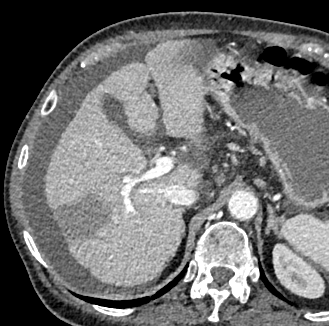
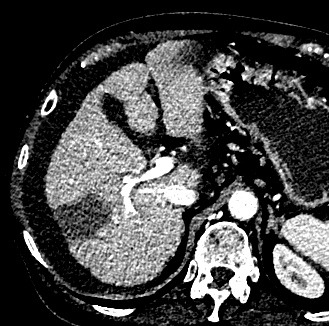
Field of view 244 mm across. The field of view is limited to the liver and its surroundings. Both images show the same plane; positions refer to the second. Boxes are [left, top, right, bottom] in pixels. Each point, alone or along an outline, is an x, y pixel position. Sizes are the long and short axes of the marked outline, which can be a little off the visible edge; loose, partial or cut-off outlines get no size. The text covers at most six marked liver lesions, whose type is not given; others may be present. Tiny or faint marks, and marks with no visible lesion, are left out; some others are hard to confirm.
CT abdomen, transverse slice, soft-tissue window, then liver window.
There is a hypoattenuating lesion in the right liver lobe, toward the back, measuring about 42 by 32 mm. It is hypoattenuating to the liver parenchyma by about 60 HU (60 versus 120 HU). Its outline runs through 89,194 97,196 108,204 111,210 110,219 91,237 80,240 69,239 64,234 55,216 55,209 64,204 72,204.